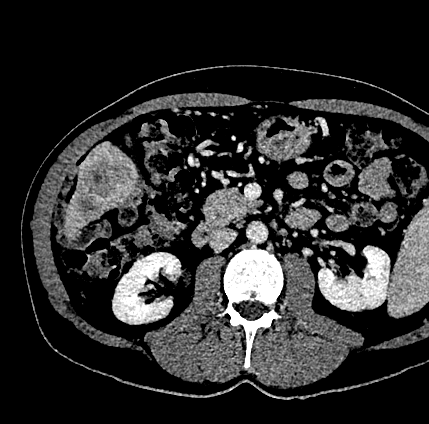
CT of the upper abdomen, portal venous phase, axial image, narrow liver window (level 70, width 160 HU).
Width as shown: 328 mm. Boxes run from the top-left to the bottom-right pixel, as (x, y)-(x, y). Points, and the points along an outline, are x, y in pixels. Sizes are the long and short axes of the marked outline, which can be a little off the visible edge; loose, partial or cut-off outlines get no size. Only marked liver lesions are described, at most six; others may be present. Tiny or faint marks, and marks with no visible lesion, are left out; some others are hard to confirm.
- Findings: One marked liver lesion appears as two separate parts on this slice. (1a) Rounded part with heterogeneous enhancement, in the right lobe, at (107, 174). It is larger on the slices above. (1b) Poorly enhancing, hypoattenuating part in the right hepatic lobe, at (86, 206). This slice passes near its lower end.